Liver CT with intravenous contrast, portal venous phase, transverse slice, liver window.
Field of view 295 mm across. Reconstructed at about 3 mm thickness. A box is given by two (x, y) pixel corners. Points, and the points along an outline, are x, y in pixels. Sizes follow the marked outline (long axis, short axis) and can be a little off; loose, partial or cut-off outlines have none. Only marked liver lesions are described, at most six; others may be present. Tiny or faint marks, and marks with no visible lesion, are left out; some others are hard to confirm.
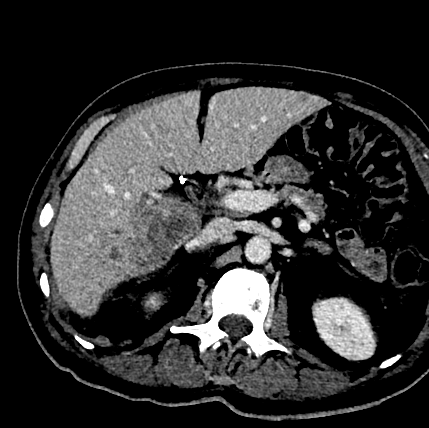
Description: Two focal liver lesions are marked on this slice. (1) 5.6 x 3.5 cm oval hypoattenuating, poorly enhancing lesion mostly in the right hepatic lobe, abutting the liver capsule, within (127, 200)-(198, 268). (2) Hypoattenuating focal lesion, 0.9 cm, in the right lobe, within (110, 248)-(121, 259). At this size, lesion 2 is too small to characterize. Lesion 1's attenuation is about 60 HU; the adjacent liver is about 90 HU.
IMPRESSION: Two liver lesions in the right lobe, the largest 5.6 cm on this slice.